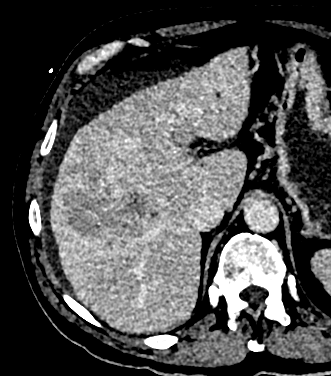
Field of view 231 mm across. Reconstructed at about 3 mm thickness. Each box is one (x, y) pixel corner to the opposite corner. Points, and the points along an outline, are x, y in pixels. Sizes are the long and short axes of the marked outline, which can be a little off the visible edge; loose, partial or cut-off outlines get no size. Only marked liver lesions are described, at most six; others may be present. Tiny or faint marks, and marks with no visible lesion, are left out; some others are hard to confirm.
Abdominal CT, portal venous phase, axial image, liver window, W 160 L 80.
{"findings": "There is a hypoattenuating lesion in the right hepatic lobe, measuring about 6.8 x 3.7 cm.", "appearance": "It is hypoattenuating to the liver parenchyma by about 20 HU (85 versus 105 HU).", "position": "(63, 183) to (157, 237).", "impression": "Hypoattenuating lesion in the right hepatic lobe, 6.8 cm on this slice."}